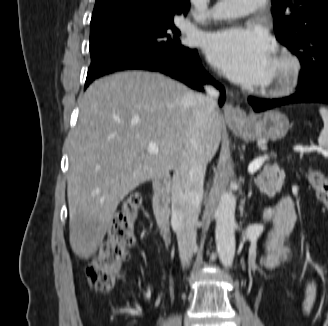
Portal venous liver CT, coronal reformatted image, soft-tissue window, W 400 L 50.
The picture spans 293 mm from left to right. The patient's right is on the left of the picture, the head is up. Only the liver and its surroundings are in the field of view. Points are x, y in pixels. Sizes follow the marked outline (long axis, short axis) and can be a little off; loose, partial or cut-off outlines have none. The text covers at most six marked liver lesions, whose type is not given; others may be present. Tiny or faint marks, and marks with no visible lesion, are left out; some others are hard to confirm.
Round hypoattenuating lesion in the right liver lobe, subcapsular, about 3.4 x 3.2 cm. Its attenuation is about 50 HU; the adjacent liver is about 70 HU.